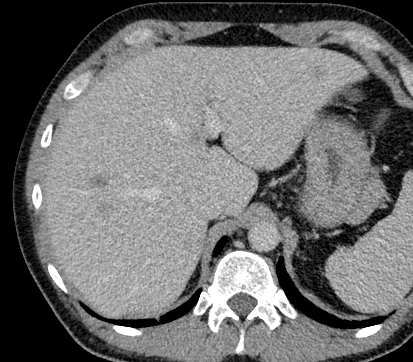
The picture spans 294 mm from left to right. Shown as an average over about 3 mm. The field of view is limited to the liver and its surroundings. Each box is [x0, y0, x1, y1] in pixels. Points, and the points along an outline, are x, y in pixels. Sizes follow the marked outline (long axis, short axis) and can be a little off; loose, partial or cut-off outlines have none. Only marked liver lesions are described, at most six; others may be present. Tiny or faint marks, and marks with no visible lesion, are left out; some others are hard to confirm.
CT of the upper abdomen, axial slice, soft-tissue window, W 350 L 50.
Description: This slice shows at least four marked liver lesions. (1) 14 x 10 mm ovoid hypoattenuating lesion in the right lobe, outline 95,175 104,176 107,180 106,185 101,188 90,187 88,183 89,178. (2) Hypoattenuating lesion, 12 x 11 mm, in the right liver lobe, outline 101,202 106,202 112,206 112,210 107,216 101,215 97,210 97,206. (3) Rounded hypoattenuating lesion, 10 x 10 mm, in the left lobe, outline 315,68 321,68 324,71 324,77 321,80 315,80 312,77 312,71. (4) Hypoattenuating focal lesion, 7 mm, in the liver, within [192, 133, 200, 141]. Lesion 4 is too small to characterize. Lesion 1 measures about 60 HU against about 100 HU in the liver around it.
Impression: Multiple liver lesions in both lobes, up to 1.4 cm here. All are hypoattenuating to the liver.